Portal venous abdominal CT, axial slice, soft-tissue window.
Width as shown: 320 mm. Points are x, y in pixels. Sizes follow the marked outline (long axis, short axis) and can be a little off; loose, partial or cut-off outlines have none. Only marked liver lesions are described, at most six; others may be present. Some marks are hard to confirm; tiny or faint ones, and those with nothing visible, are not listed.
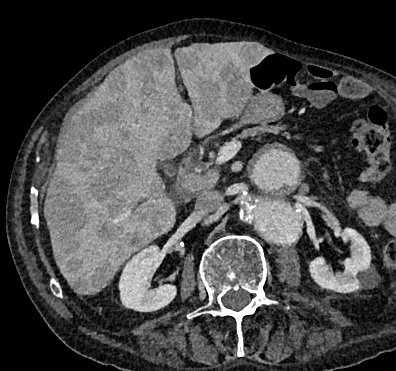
This slice shows nine marked areas that join into one lesion outside it. (1a) Large hypoattenuating part in the right liver lobe, abutting the liver capsule, at (67, 212). (1b) 5.3 x 3.9 cm hypoattenuating part in the left liver lobe, at (224, 95). (1c) Hypoattenuating part in the liver, at (148, 63). (1d) Ovoid hypoattenuating part, 2.4 x 1.7 cm, in the liver, at (175, 141). (1e) Hypoattenuating part, 2.0 x 1.6 cm, in the liver, at (116, 82). (1f) 1.8 x 1.6 cm hypoattenuating part in the left lobe, at (248, 54). Part 1a's attenuation is about 75 HU; the adjacent liver is about 95 HU. It may consist of adjoining lesions.